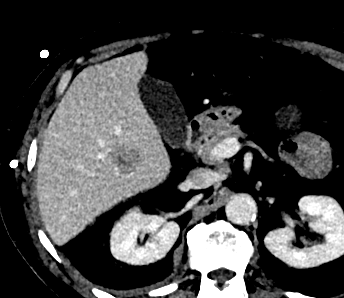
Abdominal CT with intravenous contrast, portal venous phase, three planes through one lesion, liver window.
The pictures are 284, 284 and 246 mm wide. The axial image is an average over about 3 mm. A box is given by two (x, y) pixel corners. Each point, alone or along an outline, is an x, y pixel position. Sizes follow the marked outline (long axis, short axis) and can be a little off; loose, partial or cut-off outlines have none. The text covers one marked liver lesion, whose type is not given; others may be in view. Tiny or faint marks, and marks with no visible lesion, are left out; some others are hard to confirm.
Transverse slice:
A hypoattenuating lesion is seen in the right lobe; it measures about 2.6 x 2.1 cm on this slice. It measures about 80 HU against about 105 HU in the liver around it. It lies within (110, 147)-(140, 173).
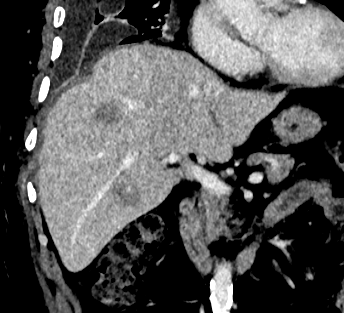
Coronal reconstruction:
2.7 x 2.0 cm. Location on the image: (110, 182)-(140, 206).
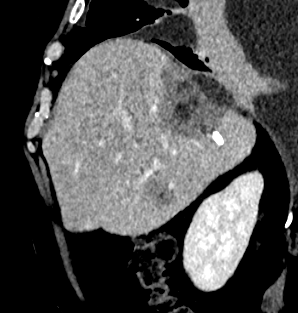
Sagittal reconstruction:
2.4 x 1.9 cm. It lies within (147, 182)-(173, 208).
IMPRESSION: The lesion spans 26 mm transverse, 23 mm anteroposterior and 23 mm craniocaudal, volume about 5.8 mL.